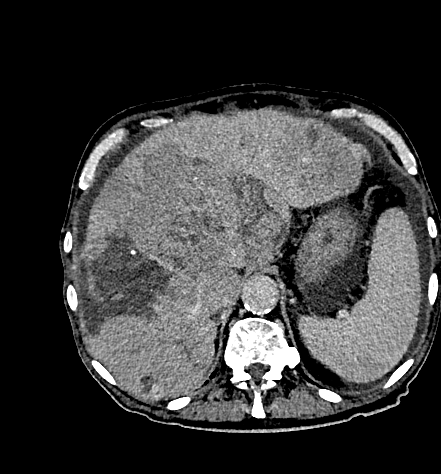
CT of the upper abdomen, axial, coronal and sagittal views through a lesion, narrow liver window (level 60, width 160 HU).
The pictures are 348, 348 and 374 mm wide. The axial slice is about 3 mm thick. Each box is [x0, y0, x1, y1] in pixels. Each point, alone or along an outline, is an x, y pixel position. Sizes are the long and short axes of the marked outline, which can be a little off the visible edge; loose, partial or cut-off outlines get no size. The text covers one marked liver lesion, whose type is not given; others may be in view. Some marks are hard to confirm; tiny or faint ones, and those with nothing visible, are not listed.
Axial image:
This slice shows a large heterogeneous mass in the liver. Its outline is notched, as when neighboring lesions touch. Location on the image: (222, 199).
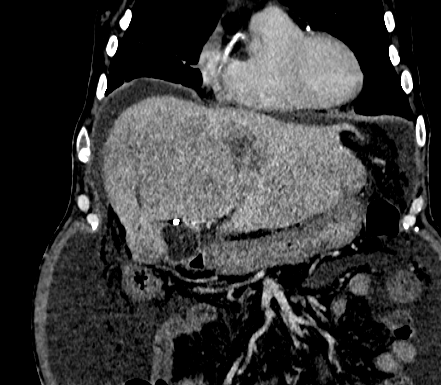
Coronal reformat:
Location on the image: (181, 157).
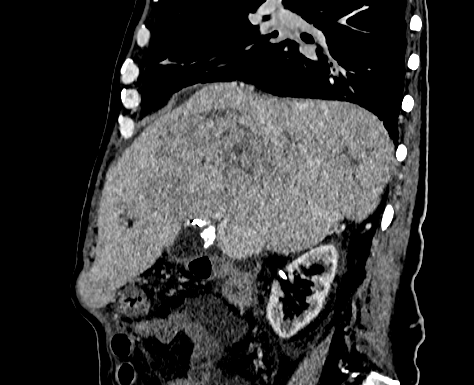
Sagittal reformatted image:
It lies at (239, 151).
Summary: Large heterogeneous mass in the liver.